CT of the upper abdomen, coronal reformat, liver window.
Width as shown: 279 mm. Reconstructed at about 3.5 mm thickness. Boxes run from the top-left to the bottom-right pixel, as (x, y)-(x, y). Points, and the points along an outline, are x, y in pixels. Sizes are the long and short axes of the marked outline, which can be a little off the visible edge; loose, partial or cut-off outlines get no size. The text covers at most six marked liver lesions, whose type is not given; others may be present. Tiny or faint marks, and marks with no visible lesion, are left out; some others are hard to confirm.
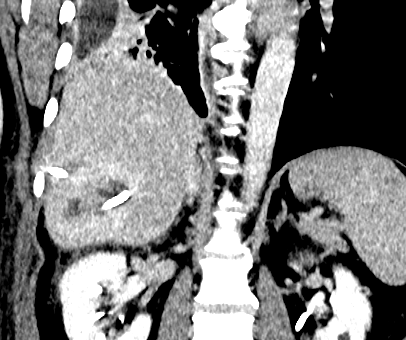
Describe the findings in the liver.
A hypoattenuating lesion is seen in the right liver lobe.
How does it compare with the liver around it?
It is hypoattenuating to the liver parenchyma by about 35 HU (60 versus 95 HU). Its attenuation is heterogeneous, from about 25 to 85 HU. It contains markedly hyperattenuating material (over 500 HU) at (116, 196).
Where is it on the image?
Location on the image: (103, 191).